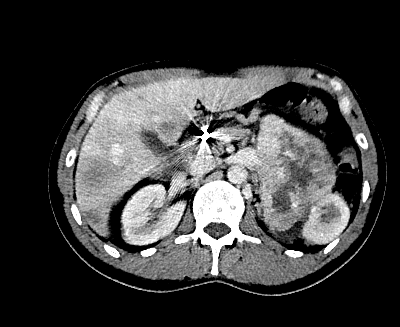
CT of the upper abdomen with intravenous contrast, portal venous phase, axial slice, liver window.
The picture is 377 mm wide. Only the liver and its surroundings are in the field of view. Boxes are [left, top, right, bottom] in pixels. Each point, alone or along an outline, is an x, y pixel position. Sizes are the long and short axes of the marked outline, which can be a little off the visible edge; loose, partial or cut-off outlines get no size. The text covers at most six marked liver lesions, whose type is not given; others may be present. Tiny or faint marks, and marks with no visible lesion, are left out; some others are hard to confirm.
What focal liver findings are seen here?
Three marked liver lesions are seen on this slice. (1) Rounded mildly hypoattenuating lesion, 30 by 27 mm, in the right liver lobe, within [81, 157, 108, 187]. (2) Hypoattenuating lesion in the liver, at (168, 128). (3) 16 by 12 mm ovoid hypoattenuating focal lesion in the right hepatic lobe, within [84, 210, 100, 223].
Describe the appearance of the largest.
Lesion 1 is hypoattenuating to the liver parenchyma by about 15 HU (70 versus 85 HU).